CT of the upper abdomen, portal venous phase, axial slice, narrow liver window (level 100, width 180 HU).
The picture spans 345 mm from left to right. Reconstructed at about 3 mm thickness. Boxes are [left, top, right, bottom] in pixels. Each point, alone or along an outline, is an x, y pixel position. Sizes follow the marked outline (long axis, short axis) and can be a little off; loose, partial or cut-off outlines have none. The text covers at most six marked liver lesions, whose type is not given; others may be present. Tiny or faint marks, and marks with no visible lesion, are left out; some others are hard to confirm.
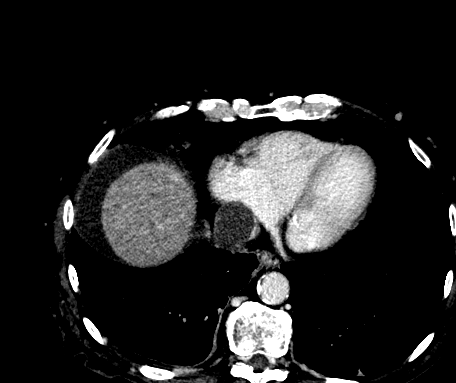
There is a poorly enhancing, hypoattenuating mass lesion in the liver. It is larger on the slices below. It is hypoattenuating to the liver parenchyma by about 50 HU (45 versus 95 HU). Position: (234, 222).